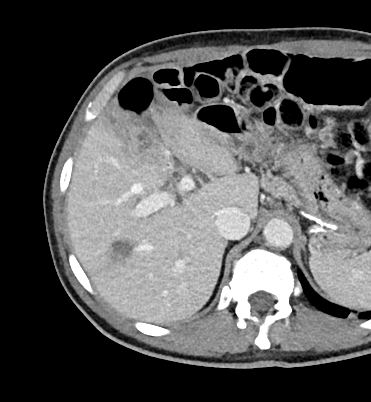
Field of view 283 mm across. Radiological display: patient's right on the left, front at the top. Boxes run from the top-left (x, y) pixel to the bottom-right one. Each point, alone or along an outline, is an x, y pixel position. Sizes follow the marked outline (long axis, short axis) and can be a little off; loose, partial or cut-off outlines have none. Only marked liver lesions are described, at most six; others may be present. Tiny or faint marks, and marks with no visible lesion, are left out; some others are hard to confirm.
Portal venous CT of the liver, transverse slice, soft-tissue window.
On this image: Two focal liver lesions are marked on this slice. (1) Hypoattenuating mass, mainly in the right lobe, at (141, 138). (2) 21 by 18 mm hypoattenuating, poorly enhancing lesion in the right lobe, within (108, 240) to (132, 263). Lesion 1 is hypoattenuating to the liver parenchyma by about 25 HU (85 versus 110 HU). It enhances unevenly, from about 45 to 110 HU.
Summary: Two liver lesions in the right lobe on this slice.